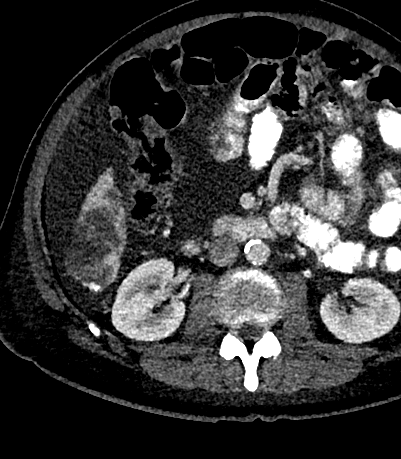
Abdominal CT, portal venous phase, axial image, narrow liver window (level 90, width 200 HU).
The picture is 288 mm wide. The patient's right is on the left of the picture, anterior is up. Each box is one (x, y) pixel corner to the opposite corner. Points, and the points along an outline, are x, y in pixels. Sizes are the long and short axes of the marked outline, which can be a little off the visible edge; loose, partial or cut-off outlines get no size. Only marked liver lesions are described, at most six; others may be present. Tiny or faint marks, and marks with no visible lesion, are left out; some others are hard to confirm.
FINDINGS: One marked liver lesion appears as two separate parts on this slice. (1a) Part, in the right hepatic lobe, at (91, 239). (1b) Poorly enhancing, hypoattenuating part, 10 by 8 mm, in the right lobe, within (106, 191) to (118, 203). Part 1a is partially enhancing, ranging from about 15 to 75 HU.